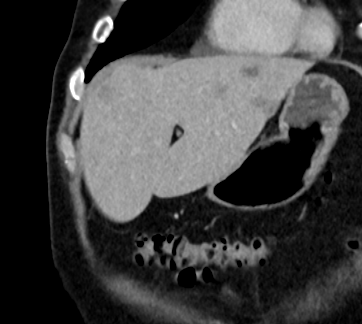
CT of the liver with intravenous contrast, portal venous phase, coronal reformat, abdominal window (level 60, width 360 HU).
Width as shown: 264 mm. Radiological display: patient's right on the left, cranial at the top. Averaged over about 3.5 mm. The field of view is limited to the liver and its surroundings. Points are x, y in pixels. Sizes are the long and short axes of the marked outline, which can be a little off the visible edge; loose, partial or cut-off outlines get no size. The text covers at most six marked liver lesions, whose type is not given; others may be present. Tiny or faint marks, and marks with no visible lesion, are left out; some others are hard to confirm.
{"findings": "There are at least four marked areas on this plane; they are parts of at least three liver lesions. (1a) Oval hypoattenuating part in the left hepatic lobe, at (260, 103). Only its margin lies in this plane. (2) Hypoattenuating lesion, 1.7 x 1.4 cm, in the liver, at (104, 92). (1b) Ovoid poorly enhancing, hypoattenuating part in the left lobe, at (253, 70). Only its margin lies in this plane. (3) 0.8 x 0.6 cm hypoattenuating focal lesion in the left liver lobe, at (221, 89). Lesion 3 is too small to characterize.", "appearance": "Part 1a is hypoattenuating to the liver parenchyma by about 30 HU (75 versus 105 HU).", "impression": "Multiple liver lesions. All are hypoattenuating to the liver."}